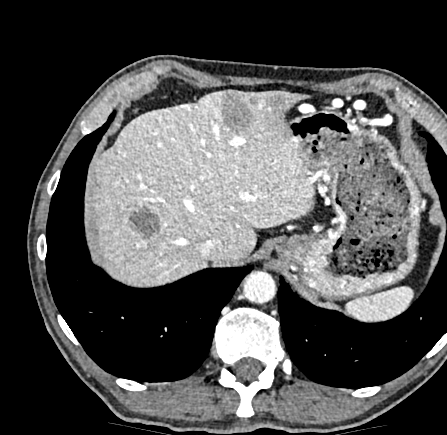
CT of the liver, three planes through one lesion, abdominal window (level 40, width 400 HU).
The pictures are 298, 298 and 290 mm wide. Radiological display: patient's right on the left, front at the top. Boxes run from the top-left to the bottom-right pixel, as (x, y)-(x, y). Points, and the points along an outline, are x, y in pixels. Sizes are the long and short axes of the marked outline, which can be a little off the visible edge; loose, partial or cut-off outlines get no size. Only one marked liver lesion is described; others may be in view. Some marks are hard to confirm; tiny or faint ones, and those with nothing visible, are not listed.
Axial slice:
Oval hypoattenuating focal lesion in the left hepatic lobe, about 2.8 x 2.0 cm. It is hypoattenuating to the liver parenchyma by about 60 HU (85 versus 145 HU). Its outline runs through (227, 93) (237, 94) (247, 104) (251, 112) (251, 121) (242, 131) (236, 132) (232, 130) (223, 121) (222, 102) (223, 97).
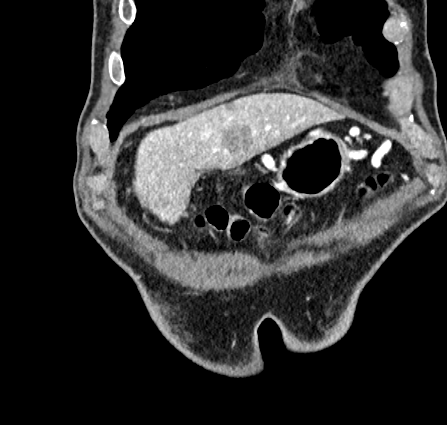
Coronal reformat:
2.2 x 2.2 cm. Outline: (232, 125) (245, 125) (249, 128) (251, 145) (245, 154) (232, 154) (222, 145) (222, 134) (226, 128).
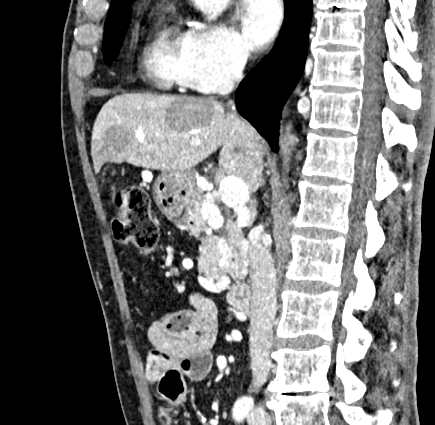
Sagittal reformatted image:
2.4 x 2.0 cm. Its outline runs through (112, 125) (125, 126) (130, 131) (131, 139) (129, 145) (124, 151) (111, 155) (101, 151) (100, 138) (104, 129).
Summary: The lesion has a longest axial diameter of 28 mm over all slices, spans 21 mm from top to bottom and holds about 5.8 mL.